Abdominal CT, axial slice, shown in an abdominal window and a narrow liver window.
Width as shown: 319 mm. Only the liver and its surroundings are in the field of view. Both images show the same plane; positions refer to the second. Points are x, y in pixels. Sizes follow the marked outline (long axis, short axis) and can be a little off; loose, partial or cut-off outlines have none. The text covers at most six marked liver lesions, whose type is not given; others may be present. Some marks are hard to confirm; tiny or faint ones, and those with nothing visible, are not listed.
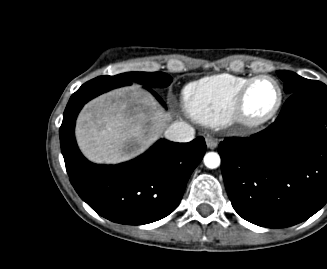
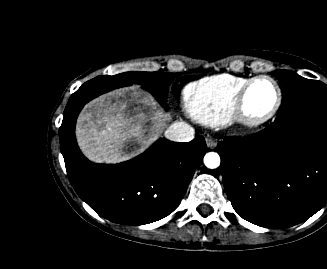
FINDINGS: One marked liver lesion appears as at least two separate parts on this slice. (1a) Large hypoattenuating part, mainly in the right lobe, at (135, 107). (1b) 23 by 19 mm hypoattenuating part in the right hepatic lobe, at (131, 145). Part 1a's attenuation is about 70 HU; the adjacent liver is about 100 HU. It could be a cluster of lesions or two adjacent lesions that have merged.